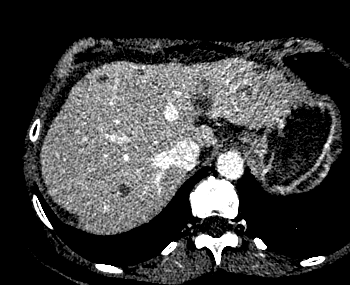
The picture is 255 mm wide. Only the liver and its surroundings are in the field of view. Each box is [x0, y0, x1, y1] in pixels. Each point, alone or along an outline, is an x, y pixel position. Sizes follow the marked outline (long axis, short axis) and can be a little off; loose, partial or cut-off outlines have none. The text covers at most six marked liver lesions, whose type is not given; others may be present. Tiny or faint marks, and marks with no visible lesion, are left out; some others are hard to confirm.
CT of the liver, portal venous phase, axial image, liver window, W 160 L 110.
FINDINGS: This slice shows at least five marked liver lesions. (1) 2.3 x 1.6 cm ovoid hypoattenuating lesion in the liver, outline 204,82 207,82 209,84 212,103 210,108 206,112 201,112 195,109 191,99. (2) Hypoattenuating lesion, 0.8 cm, in the right liver lobe, posteriorly, outline 121,185 125,185 129,188 129,192 126,195 121,194 119,190 119,187. (3) 0.8 x 0.6 cm hypoattenuating lesion in the right hepatic lobe, toward the front, outline 100,75 106,76 106,80 104,82 99,82 97,80. (4) Hypoattenuating focal lesion in the left liver lobe, at (258, 68). It is larger on the slices below. (5) 0.5 cm hypoattenuating focal lesion in the liver, outline 138,70 141,70 143,72 142,74 139,74 137,72. At this size, lesions 3 and 5 are too small to characterize. Lesion 1 is hypoattenuating to the liver parenchyma by about 45 HU (80 versus 125 HU).
Summary: Multiple liver lesions in both lobes, up to 2.3 cm here. All are hypoattenuating to the liver.